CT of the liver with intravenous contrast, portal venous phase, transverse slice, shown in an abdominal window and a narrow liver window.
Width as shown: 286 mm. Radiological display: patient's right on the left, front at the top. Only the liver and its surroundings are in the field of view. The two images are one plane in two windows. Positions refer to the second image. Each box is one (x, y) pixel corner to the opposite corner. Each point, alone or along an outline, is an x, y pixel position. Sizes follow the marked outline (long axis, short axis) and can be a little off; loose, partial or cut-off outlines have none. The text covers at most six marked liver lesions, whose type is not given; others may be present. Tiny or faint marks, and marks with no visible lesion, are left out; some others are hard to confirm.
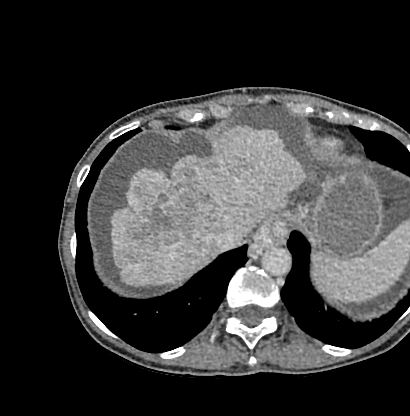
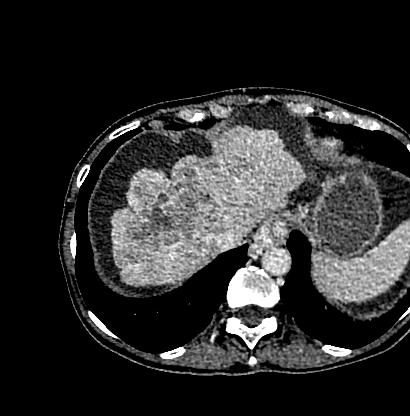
Description: There is a large hypoattenuating mass mainly in the right lobe. It measures about 85 HU against about 105 HU in the liver around it. It shows heterogeneous contrast enhancement, from about 45 to 120 HU. It lies at (164, 210).
Impression: Large hypoattenuating mass mainly in the right lobe on this slice.